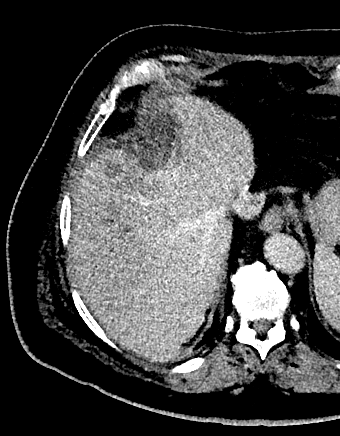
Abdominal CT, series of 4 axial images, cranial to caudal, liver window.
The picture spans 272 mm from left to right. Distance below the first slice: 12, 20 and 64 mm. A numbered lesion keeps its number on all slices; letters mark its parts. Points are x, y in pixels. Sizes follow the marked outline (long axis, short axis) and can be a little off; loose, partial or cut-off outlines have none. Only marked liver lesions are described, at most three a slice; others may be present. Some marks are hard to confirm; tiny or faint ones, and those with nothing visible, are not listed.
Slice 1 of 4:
This slice shows three marked areas that join into one lesion outside it. (1a) 6.5 x 4.9 cm hypoattenuating part in the liver, at (156, 142). (1b) 1.6 x 1.3 cm hypoattenuating part in the right liver lobe, at (111, 170). (1c) Mildly hypoattenuating part in the right hepatic lobe, at (113, 212). Part 1a measures about 20 HU against about 65 HU in the liver around it.
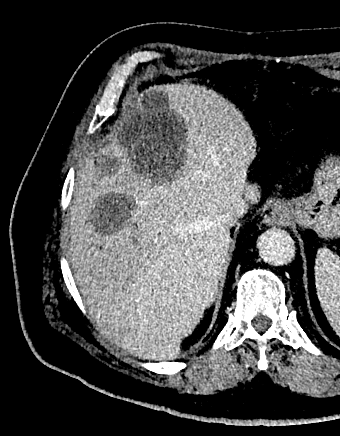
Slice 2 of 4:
This slice shows two marked areas that join into one lesion outside it. (1a) Lobulated hypoattenuating part in the liver, 8.6 x 6.3 cm overall, at (152, 135). (1b) Hypoattenuating part, 4.1 x 3.3 cm, in the right hepatic lobe, at (112, 212). Part 1a measures about 15 HU against about 65 HU in the liver around it. It may consist of adjoining lesions.
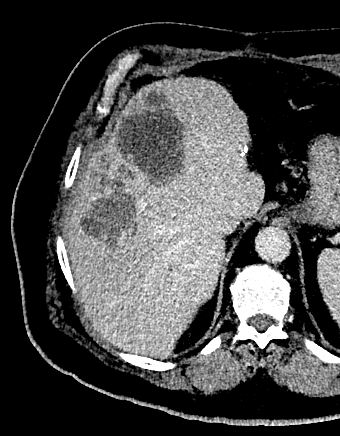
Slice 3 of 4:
This slice shows two marked areas that join into one lesion outside it. (1a) Oval hypoattenuating part, 7.6 x 5.5 cm, in the liver, at (150, 139). (1b) Hypoattenuating part in the right liver lobe, 7.4 x 4.4 cm overall, at (108, 217). Part 1a measures about 15 HU against about 65 HU in the liver around it.
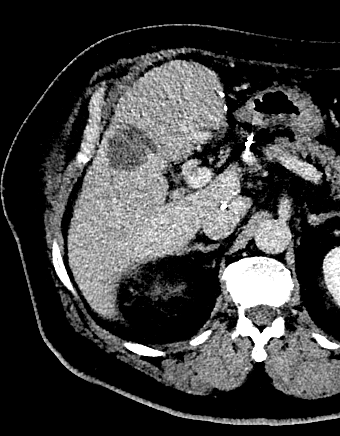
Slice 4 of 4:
(1) A round hypoattenuating focal lesion is seen mainly in the right lobe. This slice passes near its lower end. Its attenuation is about 20 HU; the adjacent liver is about 65 HU. It lies at (126, 148).
Impression: Marked liver lesions in the right lobe; areas that are separate on one slice join above or below it.